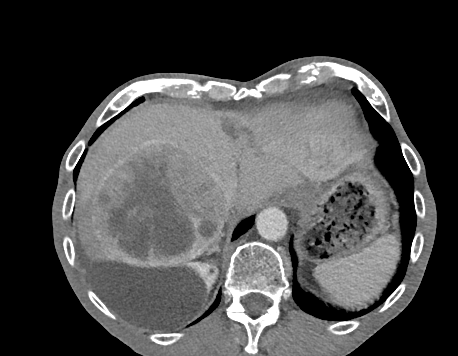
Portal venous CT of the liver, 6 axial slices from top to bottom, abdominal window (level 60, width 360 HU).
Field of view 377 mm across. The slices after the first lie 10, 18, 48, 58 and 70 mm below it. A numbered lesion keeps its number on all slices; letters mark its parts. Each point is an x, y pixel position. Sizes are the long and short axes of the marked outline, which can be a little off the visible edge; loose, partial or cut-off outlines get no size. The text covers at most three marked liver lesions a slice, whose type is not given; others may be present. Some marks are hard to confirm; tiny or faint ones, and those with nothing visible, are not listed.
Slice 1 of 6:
This slice shows at least two marked liver lesions. (1) Hypoattenuating mass lesion, 11.1 x 9.8 cm, mainly in the right lobe, at (160, 206). (2) Hypoattenuating lesion, in the left hepatic lobe, at (233, 127). Lesion 1's attenuation is about 55 HU; the adjacent liver is about 90 HU. It is partially enhancing, ranging from about 20 to 90 HU.
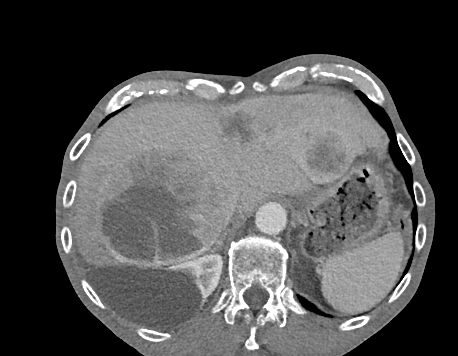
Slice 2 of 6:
Three focal liver lesions are marked on this slice. (1) 10.4 x 9.2 cm round hypoattenuating lesion mostly in the right hepatic lobe, at (165, 207). (3) 3.6 x 3.4 cm round hypoattenuating mass lesion in the left lobe, at (327, 155). (2) Rounded hypoattenuating, poorly enhancing lesion, 3.1 x 2.6 cm, in the left lobe, at (237, 127). Lesion 1 is hypoattenuating to the liver parenchyma by about 45 HU (45 versus 90 HU). It enhances only in part, measuring from about 15 to 90 HU.
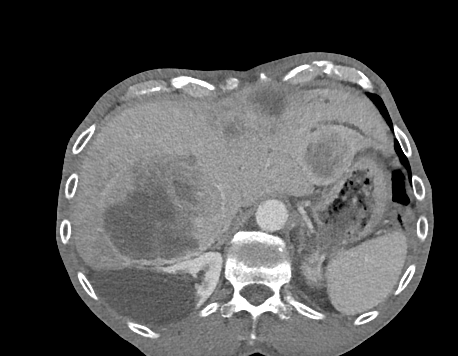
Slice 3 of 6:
Four focal liver lesions are marked on this slice. (1) Hypoattenuating lesion, 10.0 x 8.9 cm, mostly in the right hepatic lobe, at (163, 209). (3) Round hypoattenuating lesion, 4.0 x 3.4 cm, in the left hepatic lobe, at (325, 157). (4) Poorly enhancing, hypoattenuating mass lesion, in the left hepatic lobe, at (268, 99). It is larger on the slices below. Lesion 1 is hypoattenuating to the liver parenchyma by about 45 HU (45 versus 90 HU). It is partially enhancing, ranging from about 15 to 90 HU.
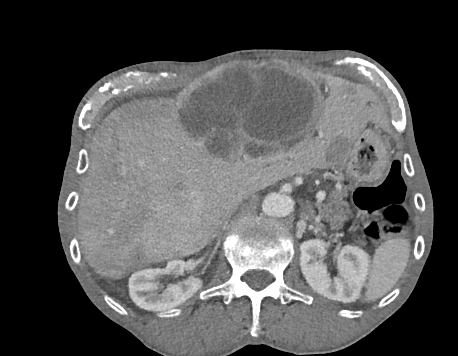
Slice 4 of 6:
At least three marked liver lesions are seen on this slice. (4) Ovoid hypoattenuating lesion, 11.8 x 7.5 cm, mainly in the left lobe, at (254, 111). (3) Rounded hypoattenuating lesion, 2.6 x 2.3 cm, in the left lobe, at (339, 152). (5) Faintly hypoattenuating lesion in the right lobe, at (135, 111). Lesion 4 is hypoattenuating to the liver parenchyma by about 60 HU (30 versus 90 HU).
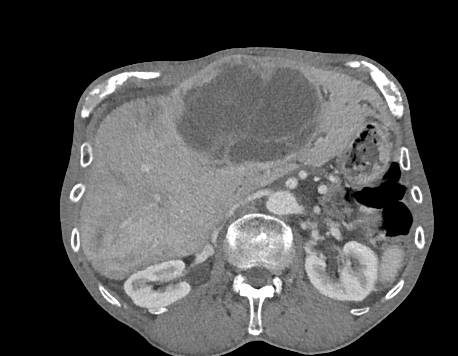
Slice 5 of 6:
There are three marked areas on this slice; they are parts of two liver lesions. (4a) 12.0 x 8.4 cm hypoattenuating part mainly in the left lobe, at (248, 112). (4b) Hypoattenuating part, in the liver, at (149, 117). (6) Hypoattenuating lesion in the right hepatic lobe, at (96, 242). Part 4a is hypoattenuating to the liver parenchyma by about 60 HU (30 versus 90 HU).
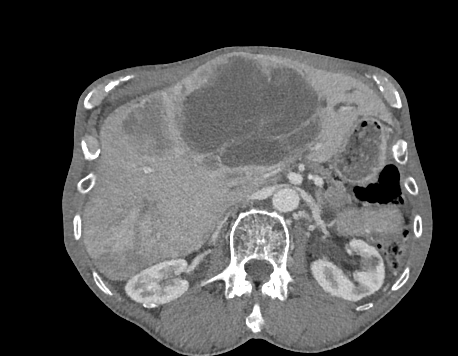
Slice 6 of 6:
This slice shows three marked areas, which belong to two liver lesions. (4a) Hypoattenuating part, 11.9 x 9.2 cm, mostly in the left hepatic lobe, at (252, 111). (4b) Rounded hypoattenuating, poorly enhancing part, 4.9 x 4.4 cm, mainly in the right lobe, at (146, 126). (7) Hypoattenuating lesion in the right lobe, at (132, 259). Part 4a measures about 30 HU against about 95 HU in the liver around it.
Summary: Seven marked liver lesions are seen on these slices in both lobes.